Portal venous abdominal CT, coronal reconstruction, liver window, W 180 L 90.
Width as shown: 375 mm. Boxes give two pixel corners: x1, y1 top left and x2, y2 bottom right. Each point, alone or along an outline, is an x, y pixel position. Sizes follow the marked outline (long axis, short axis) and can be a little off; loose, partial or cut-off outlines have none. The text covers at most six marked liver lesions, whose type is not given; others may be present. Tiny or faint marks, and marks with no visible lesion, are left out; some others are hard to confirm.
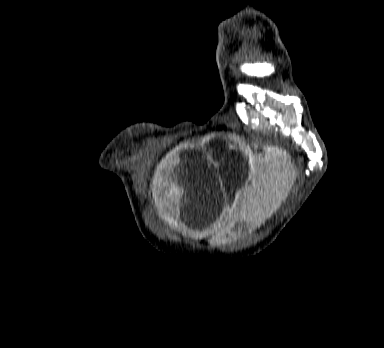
On this image: There is a large hypoattenuating mass in the left liver lobe. Its attenuation is about 40 HU; the adjacent liver is about 90 HU. It is partially enhancing, ranging from about 25 to 95 HU. It lies at (198, 194).
IMPRESSION: Large hypoattenuating mass in the left liver lobe.